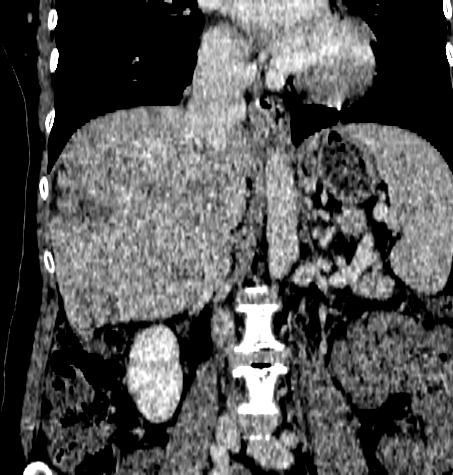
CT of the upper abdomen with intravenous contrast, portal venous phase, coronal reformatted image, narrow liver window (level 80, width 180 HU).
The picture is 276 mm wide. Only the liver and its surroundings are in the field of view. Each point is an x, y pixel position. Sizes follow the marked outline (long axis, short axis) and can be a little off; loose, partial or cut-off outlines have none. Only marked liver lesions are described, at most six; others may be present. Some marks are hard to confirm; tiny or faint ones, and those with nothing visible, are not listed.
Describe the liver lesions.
This plane shows four marked areas, which belong to two liver lesions. (1a) Slightly hypoattenuating part, in the right lobe, at (93, 309). Only its margin lies in this plane. (1b) Hypoattenuating part in the right lobe, at (83, 210). This plane passes near its edge. (2) Hypoattenuating, poorly enhancing lesion, in the right liver lobe, at (183, 273). (1c) Hypoattenuating part, in the right hepatic lobe, at (65, 168). Only its margin lies in this plane.
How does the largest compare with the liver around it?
Part 1a's attenuation is about 75 HU; the adjacent liver is about 90 HU. It enhances unevenly, from about 40 to 100 HU.